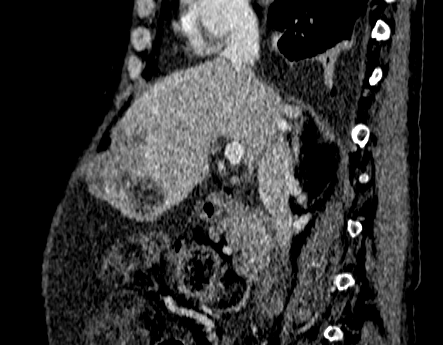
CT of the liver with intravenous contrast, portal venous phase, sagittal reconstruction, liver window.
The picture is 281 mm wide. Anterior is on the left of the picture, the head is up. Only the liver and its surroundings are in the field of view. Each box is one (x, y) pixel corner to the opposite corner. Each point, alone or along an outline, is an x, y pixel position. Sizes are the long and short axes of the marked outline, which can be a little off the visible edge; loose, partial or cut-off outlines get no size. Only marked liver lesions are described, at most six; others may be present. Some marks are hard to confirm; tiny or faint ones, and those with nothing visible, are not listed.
{"findings": "A large hypoattenuating lesion is seen in the left lobe.", "appearance": "It is hypoattenuating to the liver parenchyma by about 35 HU (70 versus 105 HU). It is partially enhancing, ranging from about 30 to 100 HU. It could be a cluster of lesions or two adjacent lesions that have merged.", "position": "(118, 169).", "impression": "Large hypoattenuating lesion in the left lobe."}